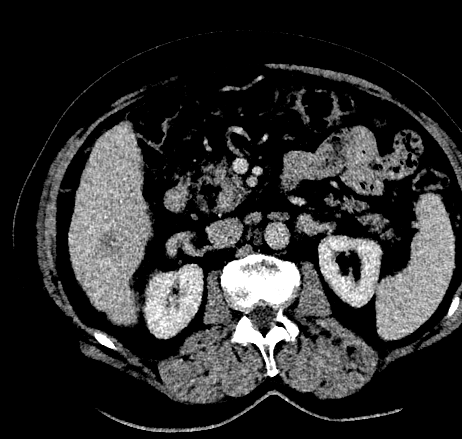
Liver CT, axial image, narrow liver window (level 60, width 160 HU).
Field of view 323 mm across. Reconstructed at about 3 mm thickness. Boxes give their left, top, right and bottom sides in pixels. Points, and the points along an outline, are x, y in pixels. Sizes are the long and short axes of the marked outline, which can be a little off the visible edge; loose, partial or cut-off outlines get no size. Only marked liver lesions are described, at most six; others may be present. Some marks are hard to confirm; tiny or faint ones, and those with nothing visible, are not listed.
Round hypoattenuating focal lesion in the right liver lobe, about 18 x 17 mm. It measures about 60 HU against about 80 HU in the liver around it. It lies within left=98, top=230, right=121, bottom=254.